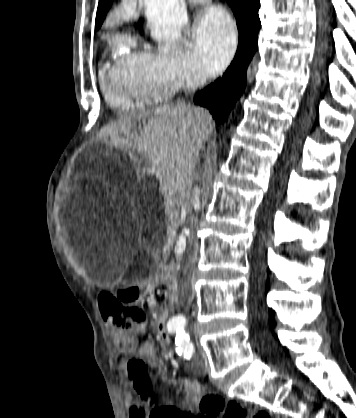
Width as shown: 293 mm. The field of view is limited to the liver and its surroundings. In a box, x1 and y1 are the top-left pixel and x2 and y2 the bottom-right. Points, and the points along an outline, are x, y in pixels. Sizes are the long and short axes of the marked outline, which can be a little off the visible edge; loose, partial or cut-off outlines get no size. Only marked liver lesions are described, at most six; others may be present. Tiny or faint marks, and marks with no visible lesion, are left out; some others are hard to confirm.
Portal venous CT of the liver, sagittal reformatted image, liver window, W 200 L 80.
This plane shows at least two marked liver lesions. (1) Large hypoattenuating, poorly enhancing mass lesion, mostly in the left hepatic lobe, at (117, 225). (2) Hypoattenuating lesion in the left liver lobe, at (138, 124). Only its margin lies in this plane. Lesion 1 measures about 35 HU against about 85 HU in the liver around it.